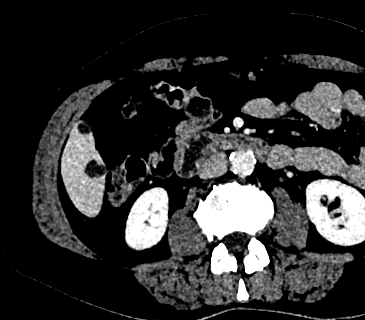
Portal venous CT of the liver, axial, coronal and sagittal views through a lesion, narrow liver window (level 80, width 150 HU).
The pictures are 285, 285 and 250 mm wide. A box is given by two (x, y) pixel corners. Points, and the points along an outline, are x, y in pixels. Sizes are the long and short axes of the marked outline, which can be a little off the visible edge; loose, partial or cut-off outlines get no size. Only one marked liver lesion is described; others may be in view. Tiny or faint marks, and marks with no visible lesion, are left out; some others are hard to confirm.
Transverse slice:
A rounded hypoattenuating lesion is seen in the right lobe; it measures about 15 by 13 mm on this slice. It measures about 15 HU against about 110 HU in the liver around it. Its margin is well defined. Outline: (90, 161) (97, 162) (103, 168) (102, 174) (97, 176) (89, 176) (86, 173) (85, 168).
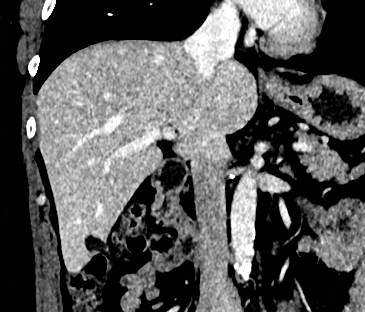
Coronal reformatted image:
16 by 12 mm. Its outline runs through (88, 236) (99, 238) (103, 243) (101, 249) (94, 251) (88, 250) (85, 243) (85, 239).
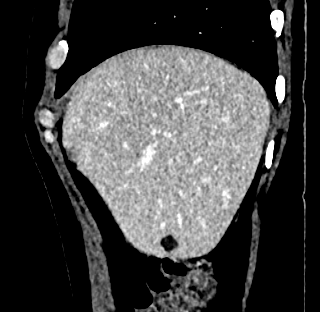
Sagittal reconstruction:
13 by 12 mm. Its outline runs through (166, 236) (171, 236) (176, 241) (176, 246) (174, 249) (170, 251) (165, 250) (161, 245) (161, 239).
Conclusion: The lesion has a longest axial diameter of 15 mm over all slices, spans 13 mm from top to bottom and holds about 1.2 mL.